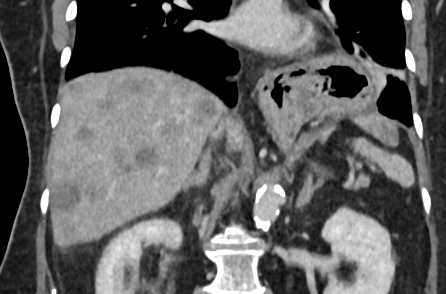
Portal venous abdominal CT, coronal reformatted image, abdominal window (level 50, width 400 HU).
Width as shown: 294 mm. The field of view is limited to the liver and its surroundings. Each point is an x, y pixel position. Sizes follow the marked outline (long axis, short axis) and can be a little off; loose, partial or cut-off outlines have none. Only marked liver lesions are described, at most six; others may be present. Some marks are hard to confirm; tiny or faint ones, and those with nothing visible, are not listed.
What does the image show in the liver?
This plane shows at least eight marked areas, which belong to at least seven liver lesions. (1a) Hypoattenuating part in the right liver lobe, at (137, 155). (2) Lobulated hypoattenuating lesion in the right liver lobe, 35 by 22 mm overall, at (66, 196). (1b) Hypoattenuating part, in the right liver lobe, at (130, 87). (3) Round poorly enhancing, hypoattenuating lesion, 17 by 16 mm, in the liver, at (204, 107). (4) 11 by 10 mm rounded poorly enhancing, hypoattenuating lesion in the right hepatic lobe, at (85, 132). (5) Oval hypoattenuating, poorly enhancing focal lesion, 12 by 9 mm, in the left lobe, subcapsular, at (388, 133).
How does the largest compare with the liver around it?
Part 1a is hypoattenuating to the liver parenchyma by about 30 HU (70 versus 100 HU). It enhances only in part, measuring from about 35 to 95 HU.